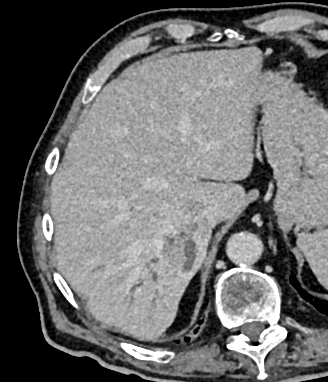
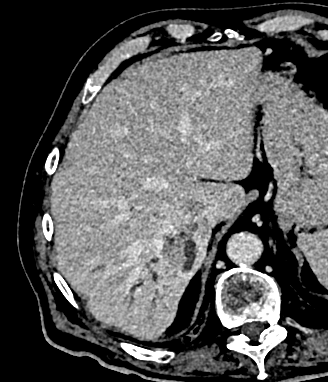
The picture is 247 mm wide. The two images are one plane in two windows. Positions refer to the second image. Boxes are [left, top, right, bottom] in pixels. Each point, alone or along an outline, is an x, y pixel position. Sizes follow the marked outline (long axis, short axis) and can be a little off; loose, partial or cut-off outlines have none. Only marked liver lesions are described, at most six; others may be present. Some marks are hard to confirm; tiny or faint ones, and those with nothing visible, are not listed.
CT of the upper abdomen with intravenous contrast, portal venous phase, axial image, soft-tissue window, then liver window.
On this image: Hypoattenuating mass lesion mostly in the right hepatic lobe. Its attenuation is about 80 HU; the adjacent liver is about 115 HU. It enhances only in part, measuring from about 25 to 105 HU. Its outline is notched, as when neighboring lesions touch. Location on the image: (179, 250).
Impression: Hypoattenuating mass lesion mostly in the right hepatic lobe on this slice.